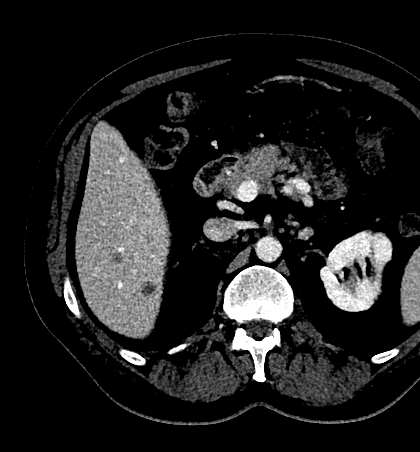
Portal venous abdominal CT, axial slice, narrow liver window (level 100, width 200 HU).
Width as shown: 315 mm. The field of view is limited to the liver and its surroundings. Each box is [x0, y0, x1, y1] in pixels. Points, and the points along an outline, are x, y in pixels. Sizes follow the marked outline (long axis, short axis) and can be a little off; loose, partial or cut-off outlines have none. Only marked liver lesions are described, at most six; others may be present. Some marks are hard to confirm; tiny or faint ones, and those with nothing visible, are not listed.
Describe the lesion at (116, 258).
Hypoattenuating lesion in the right hepatic lobe. It is larger on the slices above.
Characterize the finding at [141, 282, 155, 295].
Round hypoattenuating, poorly enhancing lesion in the right hepatic lobe, about 12 by 10 mm. It is hypoattenuating to the liver parenchyma by about 65 HU (50 versus 115 HU). It is well circumscribed.